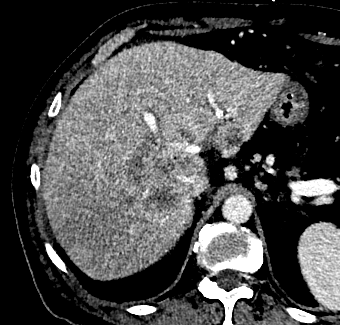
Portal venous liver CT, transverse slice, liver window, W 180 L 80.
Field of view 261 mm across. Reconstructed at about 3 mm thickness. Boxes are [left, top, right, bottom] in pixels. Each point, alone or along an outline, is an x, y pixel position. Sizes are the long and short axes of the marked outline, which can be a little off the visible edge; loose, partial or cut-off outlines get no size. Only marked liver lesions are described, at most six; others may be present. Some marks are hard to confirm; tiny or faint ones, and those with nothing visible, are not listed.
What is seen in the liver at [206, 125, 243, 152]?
Oval hypoattenuating lesion in the left lobe, subcapsular, about 29 by 20 mm. It is hypoattenuating to the liver parenchyma by about 25 HU (75 versus 100 HU). It enhances only in part, measuring from about 35 to 100 HU.
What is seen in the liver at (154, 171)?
Lobulated hypoattenuating lesion in the liver. It measures about 75 HU against about 95 HU in the liver around it. It may consist of adjoining lesions.
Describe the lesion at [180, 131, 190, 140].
Hypoattenuating focal lesion in the liver, about 9 by 7 mm.